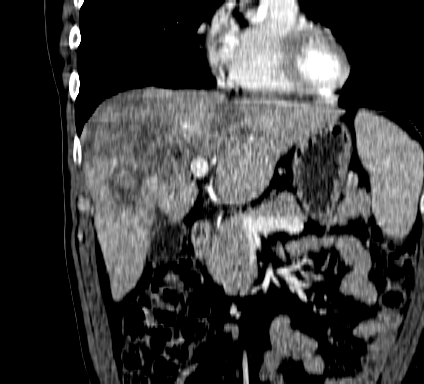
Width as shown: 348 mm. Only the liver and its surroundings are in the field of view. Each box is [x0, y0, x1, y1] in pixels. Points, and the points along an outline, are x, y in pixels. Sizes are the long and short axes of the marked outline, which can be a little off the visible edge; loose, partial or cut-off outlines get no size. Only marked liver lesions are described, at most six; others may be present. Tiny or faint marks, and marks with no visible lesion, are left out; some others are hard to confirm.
CT of the liver, coronal reconstruction, liver window, W 200 L 90.
One marked liver lesion appears as two separate parts on this plane. (1a) Large lobulated hypoattenuating part, mainly in the right lobe, at (147, 135). (1b) Hypoattenuating part mostly in the left hepatic lobe, at (227, 124). Part 1a measures about 70 HU against about 95 HU in the liver around it. It could be a cluster of lesions or two adjacent lesions that have merged.